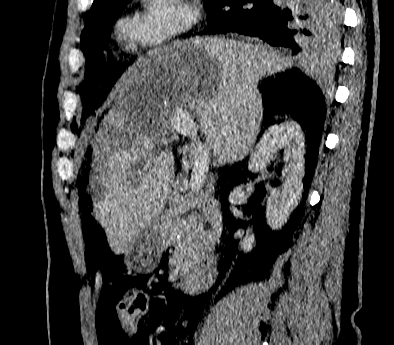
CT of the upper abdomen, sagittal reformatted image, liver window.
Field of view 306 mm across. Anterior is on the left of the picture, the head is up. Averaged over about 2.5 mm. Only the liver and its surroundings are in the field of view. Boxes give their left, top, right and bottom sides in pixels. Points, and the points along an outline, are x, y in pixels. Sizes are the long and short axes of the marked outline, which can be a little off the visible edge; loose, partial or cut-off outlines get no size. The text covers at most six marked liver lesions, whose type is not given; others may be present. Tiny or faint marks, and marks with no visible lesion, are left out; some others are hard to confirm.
Findings: One marked liver lesion appears as two separate parts on this plane. (1a) Hypoattenuating part in the liver, 14.7 x 5.8 cm overall, outline (187, 41) (203, 46) (216, 59) (217, 89) (210, 98) (196, 97) (176, 108) (166, 137) (140, 135) (130, 150) (109, 155) (101, 178) (104, 197) (96, 201) (90, 185) (99, 134) (104, 122) (118, 121) (115, 100) (128, 73) (150, 55). (1b) Hypoattenuating part, in the liver, at (139, 167). Part 1a's attenuation is about 45 HU; the adjacent liver is about 70 HU. It could be a cluster of lesions or two adjacent lesions that have merged.